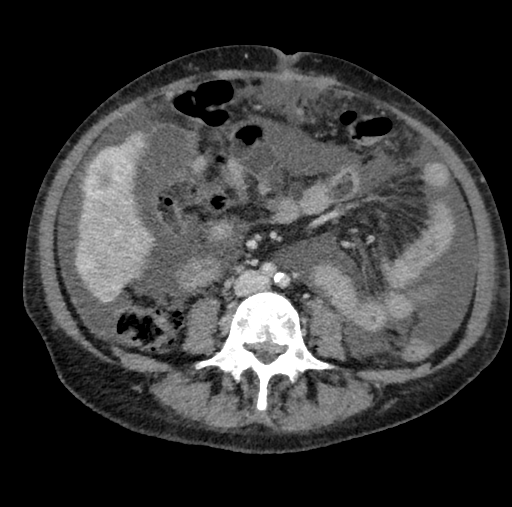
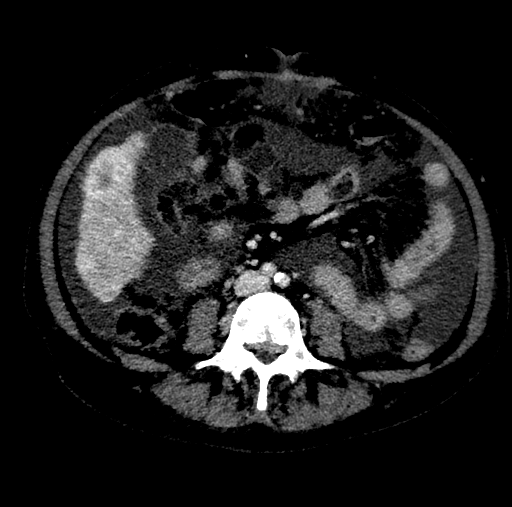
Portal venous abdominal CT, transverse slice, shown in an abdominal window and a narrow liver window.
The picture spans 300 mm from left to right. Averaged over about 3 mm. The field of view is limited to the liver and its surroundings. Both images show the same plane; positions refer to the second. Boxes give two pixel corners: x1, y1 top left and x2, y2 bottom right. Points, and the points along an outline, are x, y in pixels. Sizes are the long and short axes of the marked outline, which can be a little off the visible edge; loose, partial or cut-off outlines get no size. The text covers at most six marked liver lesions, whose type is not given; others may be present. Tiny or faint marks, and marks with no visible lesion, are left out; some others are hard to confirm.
- Findings: This slice shows a hypoattenuating focal lesion in the right hepatic lobe. It is larger on the slices below.
- Position: (104, 178).
- Impression: Hypoattenuating focal lesion in the right hepatic lobe on this slice.